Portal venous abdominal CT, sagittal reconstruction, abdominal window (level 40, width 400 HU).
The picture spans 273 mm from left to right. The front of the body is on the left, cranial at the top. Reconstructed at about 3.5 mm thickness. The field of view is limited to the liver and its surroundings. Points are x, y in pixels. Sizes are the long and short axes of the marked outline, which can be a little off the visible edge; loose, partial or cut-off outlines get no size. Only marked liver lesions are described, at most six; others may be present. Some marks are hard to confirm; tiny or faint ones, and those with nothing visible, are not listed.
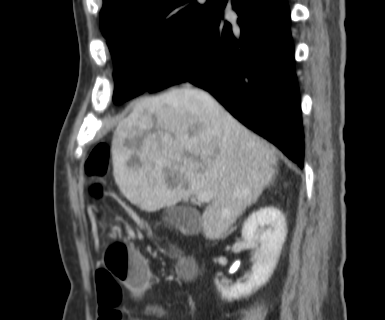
- Findings: Large lesion with heterogeneous contrast enhancement in the liver.
- Appearance: It ranges from about 45 to 125 HU.
- Position: (170, 137).
- Impression: Large lesion with heterogeneous contrast enhancement in the liver.